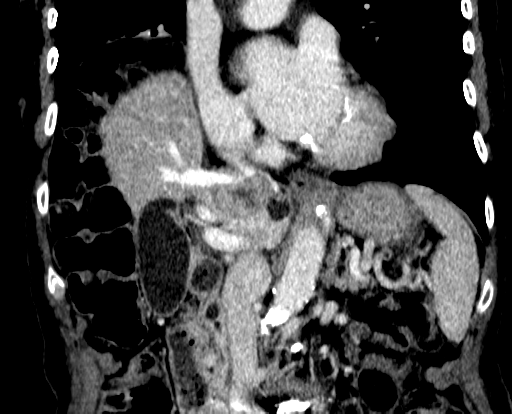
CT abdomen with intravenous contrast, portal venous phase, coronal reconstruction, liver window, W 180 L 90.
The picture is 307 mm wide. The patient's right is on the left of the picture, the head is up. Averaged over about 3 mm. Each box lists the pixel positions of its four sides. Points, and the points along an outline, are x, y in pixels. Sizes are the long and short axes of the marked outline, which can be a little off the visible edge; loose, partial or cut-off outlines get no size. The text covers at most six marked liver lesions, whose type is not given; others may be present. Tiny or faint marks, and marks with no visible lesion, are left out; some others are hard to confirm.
This plane shows two marked liver lesions. (1) Rounded hypoattenuating focal lesion, 14 x 13 mm, in the liver, within left=267, top=198, right=288, bottom=221. (2) Hypoattenuating focal lesion in the liver, at (248, 195). Lesion 1's attenuation is about 25 HU; the adjacent liver is about 100 HU. Its margin is well defined.